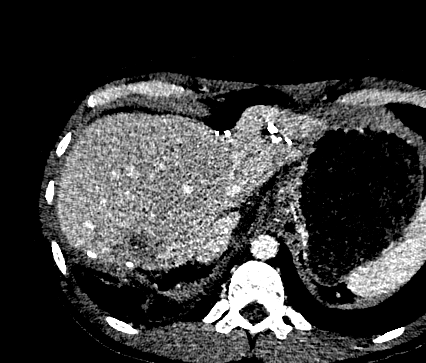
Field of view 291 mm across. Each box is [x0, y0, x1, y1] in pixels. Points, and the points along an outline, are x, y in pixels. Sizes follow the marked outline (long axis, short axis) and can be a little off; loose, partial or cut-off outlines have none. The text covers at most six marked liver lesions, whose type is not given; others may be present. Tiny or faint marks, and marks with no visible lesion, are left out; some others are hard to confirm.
CT of the upper abdomen with intravenous contrast, portal venous phase, axial image, liver window.
Description: This slice shows a hypoattenuating lesion in the right liver lobe, posteriorly. It measures about 70 HU against about 105 HU in the liver around it. Position: (136, 242).
Impression: Hypoattenuating lesion in the right liver lobe on this slice.